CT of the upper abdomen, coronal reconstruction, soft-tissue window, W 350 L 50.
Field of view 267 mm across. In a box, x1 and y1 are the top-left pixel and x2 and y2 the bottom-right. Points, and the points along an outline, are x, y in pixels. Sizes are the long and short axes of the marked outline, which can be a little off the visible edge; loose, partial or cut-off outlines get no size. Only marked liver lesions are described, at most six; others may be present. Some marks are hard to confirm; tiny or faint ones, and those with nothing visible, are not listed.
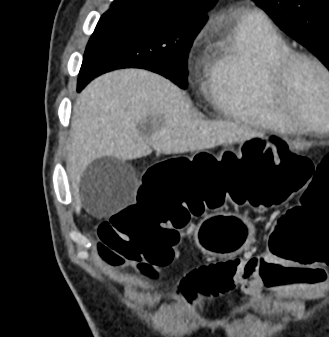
FINDINGS: There is an oval hypoattenuating focal lesion in the liver, measuring about 26 by 18 mm. It is hypoattenuating to the liver parenchyma by about 40 HU (50 versus 90 HU). Position: x1=136 y1=113 x2=165 y2=138.
Summary: Oval hypoattenuating focal lesion in the liver, 2.6 cm on this plane.